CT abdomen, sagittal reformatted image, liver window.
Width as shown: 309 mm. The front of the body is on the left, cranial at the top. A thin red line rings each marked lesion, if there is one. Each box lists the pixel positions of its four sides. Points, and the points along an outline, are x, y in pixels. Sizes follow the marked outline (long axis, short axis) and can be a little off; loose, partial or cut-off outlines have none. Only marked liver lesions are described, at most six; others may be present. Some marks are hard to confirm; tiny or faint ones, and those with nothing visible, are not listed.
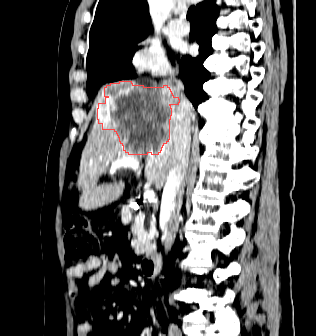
FINDINGS: Hypoattenuating lesion mainly in the left lobe, about 82 by 70 mm overall. It is hypoattenuating to the liver parenchyma by about 40 HU (45 versus 85 HU). Its attenuation is heterogeneous, from about 20 to 105 HU. It could be a cluster of lesions or two adjacent lesions that have merged.
IMPRESSION: Hypoattenuating lesion mainly in the left lobe, 8.2 cm on this plane.